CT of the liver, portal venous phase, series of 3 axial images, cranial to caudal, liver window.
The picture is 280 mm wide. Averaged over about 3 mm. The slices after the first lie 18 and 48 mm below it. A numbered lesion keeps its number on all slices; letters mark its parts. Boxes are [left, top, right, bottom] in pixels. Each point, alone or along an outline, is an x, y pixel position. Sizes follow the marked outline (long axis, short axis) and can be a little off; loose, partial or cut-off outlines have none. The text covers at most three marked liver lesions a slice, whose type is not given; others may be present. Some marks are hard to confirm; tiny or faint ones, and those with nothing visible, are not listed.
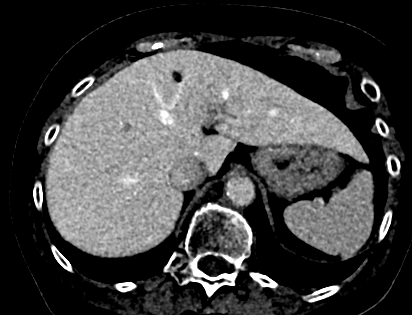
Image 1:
(1) This slice shows a hypoattenuating lesion in the left liver lobe, about 0.8 cm. It is too small to characterize. Its bounding box is [172, 71, 181, 81].
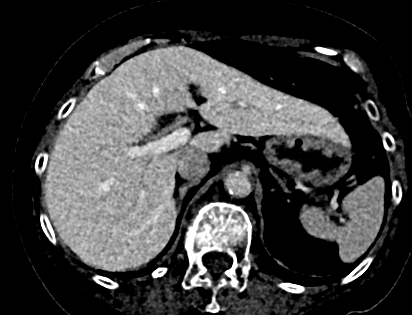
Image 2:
No marked lesion here.
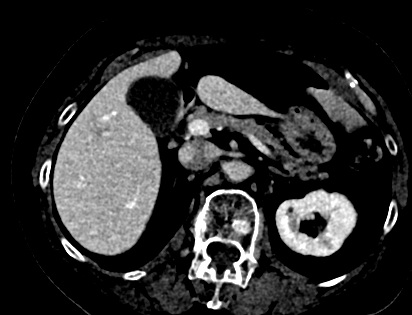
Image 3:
No liver lesion is outlined on this slice.
Impression: One liver lesion is marked in the scan in the left lobe.